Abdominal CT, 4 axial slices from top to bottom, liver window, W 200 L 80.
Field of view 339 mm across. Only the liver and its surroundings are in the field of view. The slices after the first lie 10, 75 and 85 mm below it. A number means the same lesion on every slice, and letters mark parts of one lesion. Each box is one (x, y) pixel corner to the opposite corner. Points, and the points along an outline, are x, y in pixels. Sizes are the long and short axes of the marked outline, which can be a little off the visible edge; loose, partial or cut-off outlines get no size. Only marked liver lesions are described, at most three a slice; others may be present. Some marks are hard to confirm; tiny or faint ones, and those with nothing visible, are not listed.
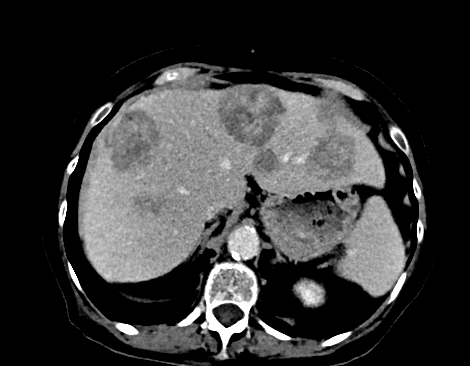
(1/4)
Four marked liver lesions are seen on this slice. (1) Lobulated hypoattenuating mass, 66 by 46 mm overall, in the left lobe, within (217, 85) to (284, 173). (2) Hypoattenuating mass, 46 by 39 mm, in the liver, within (104, 111) to (159, 170). (3) Lobulated hypoattenuating lesion, 57 by 34 mm overall, in the left liver lobe, within (307, 104) to (354, 182). Lesion 1's attenuation is about 70 HU; the adjacent liver is about 100 HU. It may consist of adjoining lesions.
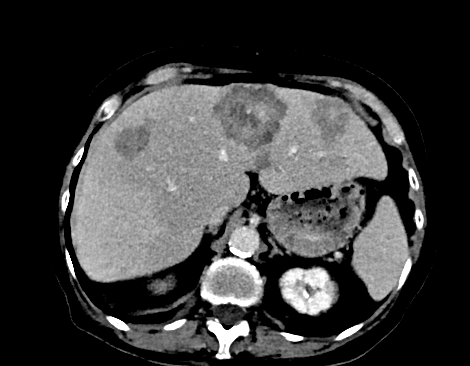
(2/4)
At least three marked liver lesions are seen on this slice. (1) Lobulated hypoattenuating mass lesion, 65 by 49 mm overall, in the left lobe, within (213, 85) to (286, 169). (3) Hypoattenuating mass, 34 by 25 mm, in the left liver lobe, within (312, 99) to (349, 144). (2) 33 by 23 mm oval hypoattenuating lesion in the liver, within (114, 121) to (151, 160). Lesion 1's attenuation is about 70 HU; the adjacent liver is about 105 HU. Its outline is notched, as when neighboring lesions touch.
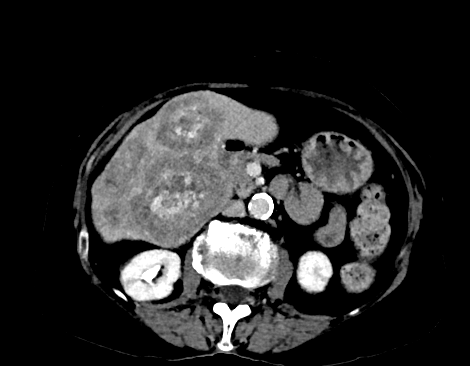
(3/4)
(4) This slice shows a faintly hypoattenuating mass in the liver, about 116 by 83 mm overall. Its attenuation is about 80 HU; the adjacent liver is about 95 HU. It is heterogeneous, ranging from about 65 to 115 HU. Its bounding box is (103, 93) to (228, 244).
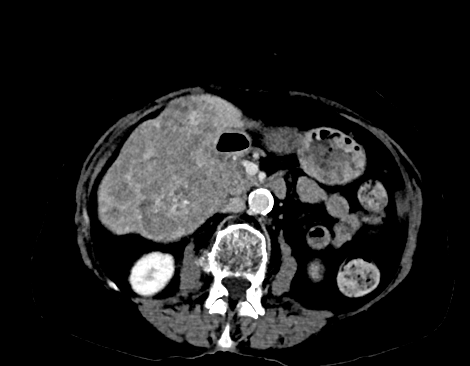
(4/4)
(4) There is a mass in the liver, subcapsular, measuring about 116 by 78 mm. Location on the image: (104, 94) to (221, 237).
Conclusion: These slices show five marked liver lesions in both lobes. The largest spans 98 mm transverse, 112 mm anteroposterior and 108 mm craniocaudal, volume about 400 mL.